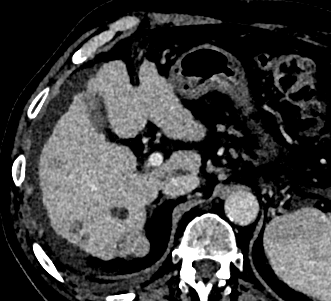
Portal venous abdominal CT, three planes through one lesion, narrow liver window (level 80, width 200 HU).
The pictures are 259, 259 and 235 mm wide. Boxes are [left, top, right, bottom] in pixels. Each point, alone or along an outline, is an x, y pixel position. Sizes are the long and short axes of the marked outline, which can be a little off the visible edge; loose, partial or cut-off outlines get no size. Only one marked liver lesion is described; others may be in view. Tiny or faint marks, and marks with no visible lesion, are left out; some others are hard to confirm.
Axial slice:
There is a hypoattenuating, poorly enhancing lesion in the right hepatic lobe, toward the back, measuring about 12 by 8 mm. It measures about 60 HU against about 95 HU in the liver around it. Position: [70, 220, 82, 233].
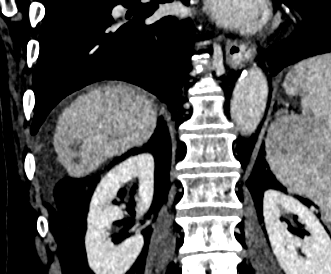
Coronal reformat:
10 by 8 mm. Its bounding box is [69, 141, 81, 151].
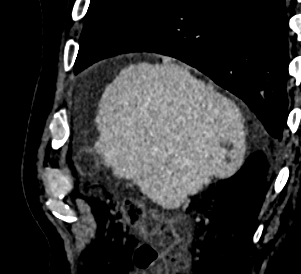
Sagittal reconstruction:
12 by 8 mm. Location on the image: [220, 141, 234, 151].
Conclusion: The lesion is 1.1 x 1.2 x 0.9 cm in extent (transverse x anteroposterior x craniocaudal), about 0.46 mL.